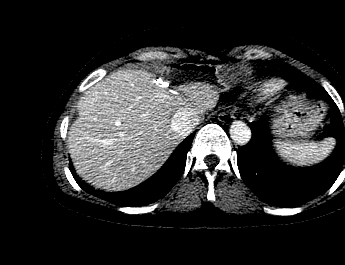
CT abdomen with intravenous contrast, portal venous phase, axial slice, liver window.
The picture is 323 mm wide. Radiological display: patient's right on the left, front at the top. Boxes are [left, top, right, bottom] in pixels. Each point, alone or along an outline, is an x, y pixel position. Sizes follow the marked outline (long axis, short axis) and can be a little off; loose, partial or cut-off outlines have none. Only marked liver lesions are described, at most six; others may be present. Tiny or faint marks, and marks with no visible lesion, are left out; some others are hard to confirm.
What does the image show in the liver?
An oval hypoattenuating, poorly enhancing lesion is seen in the right lobe; it measures about 1.1 x 0.7 cm on this slice.
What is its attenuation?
Its attenuation is about 60 HU; the adjacent liver is about 130 HU. It is well circumscribed.
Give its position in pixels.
Outline: 75,109 77,110 78,116 74,120 71,120 69,118.